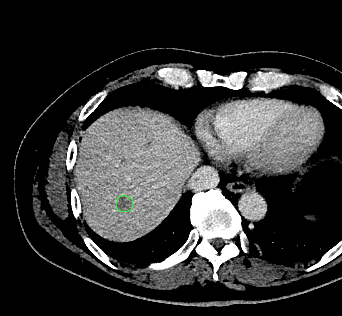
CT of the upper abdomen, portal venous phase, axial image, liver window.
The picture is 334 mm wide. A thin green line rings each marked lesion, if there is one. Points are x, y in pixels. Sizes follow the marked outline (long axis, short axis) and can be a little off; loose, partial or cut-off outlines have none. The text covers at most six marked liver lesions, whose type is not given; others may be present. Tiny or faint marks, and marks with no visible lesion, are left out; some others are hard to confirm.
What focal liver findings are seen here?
A rounded hypoattenuating focal lesion is seen in the right hepatic lobe; it measures about 1.6 x 1.5 cm on this slice.
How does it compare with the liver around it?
Its attenuation is about 55 HU; the adjacent liver is about 85 HU.